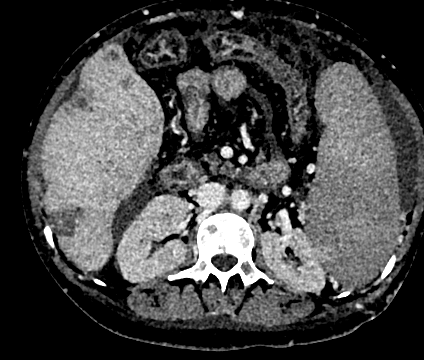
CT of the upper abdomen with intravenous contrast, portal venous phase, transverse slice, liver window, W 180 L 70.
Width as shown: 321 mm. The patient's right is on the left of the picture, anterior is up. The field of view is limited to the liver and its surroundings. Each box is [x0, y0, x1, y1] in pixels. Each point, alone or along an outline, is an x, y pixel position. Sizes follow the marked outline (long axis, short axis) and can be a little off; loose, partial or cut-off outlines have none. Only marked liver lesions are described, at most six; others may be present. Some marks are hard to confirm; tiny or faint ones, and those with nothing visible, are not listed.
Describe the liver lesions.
There are four marked areas on this slice; they are parts of three liver lesions. (1) Hypoattenuating, poorly enhancing focal lesion, 29 by 24 mm, in the right lobe, outline 65,206 80,207 84,211 83,219 77,226 73,235 71,236 58,235 54,232 48,222 48,214 51,211. (2a) Poorly enhancing, hypoattenuating part in the right liver lobe, toward the front, at (82, 98). (3) Poorly enhancing, hypoattenuating lesion, 11 by 9 mm, in the liver, outline 112,49 116,50 119,54 119,57 116,60 110,60 106,58 106,53. (2b) 9 mm hypoattenuating part in the liver, outline 126,77 130,77 132,81 128,87 124,87 121,83 122,80.
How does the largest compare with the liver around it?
Lesion 1's attenuation is about 50 HU; the adjacent liver is about 95 HU.